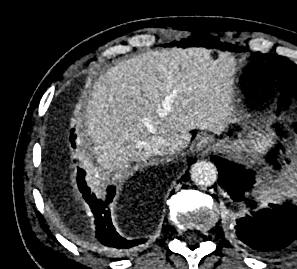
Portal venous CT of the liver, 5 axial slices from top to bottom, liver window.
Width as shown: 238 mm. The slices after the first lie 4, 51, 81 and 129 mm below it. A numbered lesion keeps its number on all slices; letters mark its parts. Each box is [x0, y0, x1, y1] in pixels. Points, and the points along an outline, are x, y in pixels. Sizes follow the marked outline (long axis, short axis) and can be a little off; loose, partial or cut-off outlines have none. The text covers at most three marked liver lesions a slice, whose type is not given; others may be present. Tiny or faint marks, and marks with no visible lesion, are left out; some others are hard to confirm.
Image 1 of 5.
(1) This slice shows a hypoattenuating focal lesion in the liver, abutting the liver capsule, about 8 mm. At this size it is too small to characterize. Its bounding box is [210, 51, 218, 59].
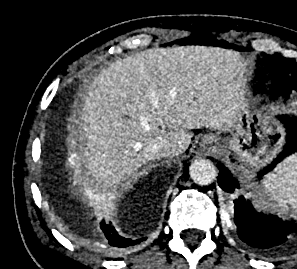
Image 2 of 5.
(2) A hypoattenuating focal lesion is seen in the liver; it measures about 5 mm on this slice. At this size it is too small to characterize. It lies within [123, 115, 128, 118].
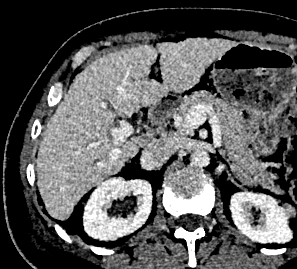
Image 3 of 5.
No liver lesion is outlined on this slice. Liver attenuation is about 105 HU.
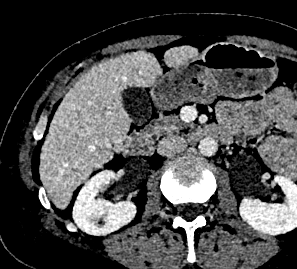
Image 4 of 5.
No marked lesion here. Liver attenuation is about 105 HU.
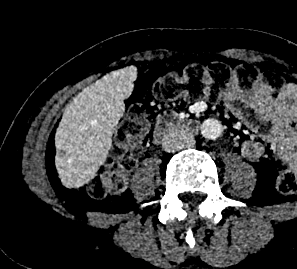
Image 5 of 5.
(3) A hypoattenuating focal lesion is seen in the liver; it measures about 4 mm on this slice. At this size it is too small to characterize. Position: [60, 150, 65, 154].
Conclusion: Three marked liver lesions are seen on these slices.